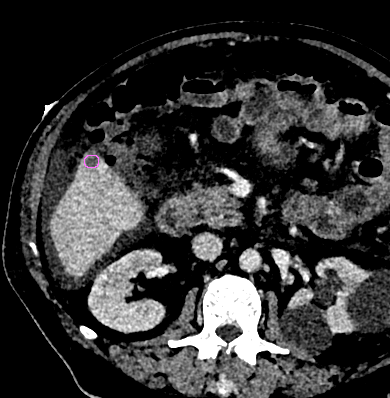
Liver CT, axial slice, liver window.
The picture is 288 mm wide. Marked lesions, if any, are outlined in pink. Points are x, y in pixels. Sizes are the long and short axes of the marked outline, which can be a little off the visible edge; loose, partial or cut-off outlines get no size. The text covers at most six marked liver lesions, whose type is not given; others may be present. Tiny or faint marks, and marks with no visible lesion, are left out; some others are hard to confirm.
A round hypoattenuating lesion is seen in the right hepatic lobe; it measures about 10 by 9 mm on this slice. It measures about 35 HU against about 85 HU in the liver around it.